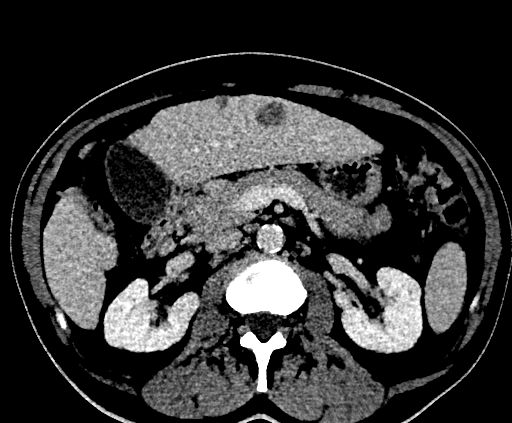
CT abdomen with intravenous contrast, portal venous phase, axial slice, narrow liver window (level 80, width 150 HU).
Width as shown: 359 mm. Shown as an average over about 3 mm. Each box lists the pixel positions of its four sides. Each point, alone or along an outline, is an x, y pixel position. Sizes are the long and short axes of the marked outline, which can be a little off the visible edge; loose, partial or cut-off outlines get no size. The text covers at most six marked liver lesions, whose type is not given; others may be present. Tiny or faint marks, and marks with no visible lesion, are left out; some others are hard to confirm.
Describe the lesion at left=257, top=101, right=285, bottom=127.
Hypoattenuating, poorly enhancing lesion in the left hepatic lobe, about 2.1 x 1.9 cm. It measures about 55 HU against about 100 HU in the liver around it.
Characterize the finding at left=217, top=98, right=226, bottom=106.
Hypoattenuating focal lesion in the left hepatic lobe, about 0.7 cm. It is too small to characterize.